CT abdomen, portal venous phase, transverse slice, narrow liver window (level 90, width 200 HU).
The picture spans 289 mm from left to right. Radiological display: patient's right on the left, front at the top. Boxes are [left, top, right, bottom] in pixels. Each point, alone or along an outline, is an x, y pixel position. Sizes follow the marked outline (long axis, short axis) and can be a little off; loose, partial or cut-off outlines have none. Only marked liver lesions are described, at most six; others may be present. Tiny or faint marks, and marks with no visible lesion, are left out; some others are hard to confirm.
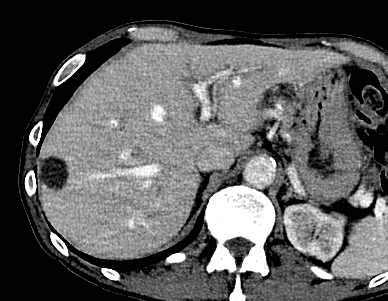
On this image: A hypoattenuating focal lesion is seen in the right hepatic lobe; it measures about 24 x 20 mm on this slice. It measures about 10 HU against about 110 HU in the liver around it. It is well defined. Outline: 51,157 61,160 65,165 66,179 64,184 59,188 48,186 41,177 42,162.
Impression: Hypoattenuating focal lesion in the right hepatic lobe, up to 2.4 cm here.